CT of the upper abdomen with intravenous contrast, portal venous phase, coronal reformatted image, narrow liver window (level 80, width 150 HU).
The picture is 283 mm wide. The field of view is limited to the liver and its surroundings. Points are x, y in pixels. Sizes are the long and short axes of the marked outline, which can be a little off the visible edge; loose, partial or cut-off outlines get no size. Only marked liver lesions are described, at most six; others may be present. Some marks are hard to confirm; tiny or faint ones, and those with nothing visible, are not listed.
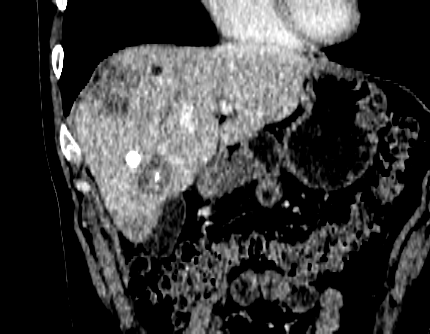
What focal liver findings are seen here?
Three marked liver lesions are seen on this plane. (1) 3.7 x 3.4 cm rounded hypoattenuating lesion in the right liver lobe, abutting the liver capsule, at (113, 86). (2) Lobulated heterogeneous mass lesion in the liver, 3.4 x 2.7 cm overall, at (154, 177). (3) 0.7 cm hypoattenuating focal lesion in the liver, at (156, 71). At this size, lesion 3 is too small to characterize.
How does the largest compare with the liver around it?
Lesion 1's attenuation is about 70 HU; the adjacent liver is about 100 HU.